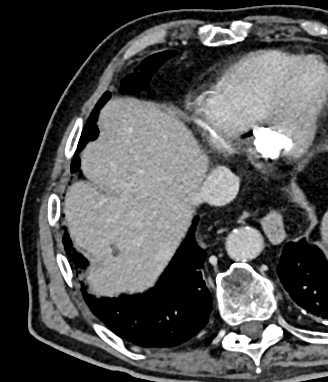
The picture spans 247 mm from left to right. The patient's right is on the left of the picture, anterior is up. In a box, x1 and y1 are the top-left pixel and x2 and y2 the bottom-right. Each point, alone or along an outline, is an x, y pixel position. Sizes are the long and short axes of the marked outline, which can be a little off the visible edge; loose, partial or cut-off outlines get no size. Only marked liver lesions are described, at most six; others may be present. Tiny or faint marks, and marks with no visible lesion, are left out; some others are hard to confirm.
CT abdomen with intravenous contrast, portal venous phase, axial slice, soft-tissue window, W 350 L 50.
On this image: Hypoattenuating lesion in the right lobe. It lies at (115, 252).
IMPRESSION: Hypoattenuating lesion in the right lobe on this slice.